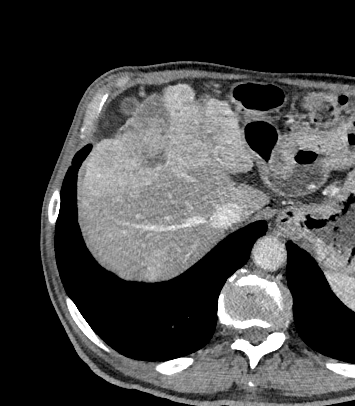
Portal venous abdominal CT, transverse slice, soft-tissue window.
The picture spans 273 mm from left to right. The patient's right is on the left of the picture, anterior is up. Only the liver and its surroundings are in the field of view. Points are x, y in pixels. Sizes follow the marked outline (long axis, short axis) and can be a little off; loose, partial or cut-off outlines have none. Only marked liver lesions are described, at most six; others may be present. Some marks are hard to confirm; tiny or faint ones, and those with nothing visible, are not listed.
Two marked liver lesions are seen on this slice. (1) 55 by 30 mm ovoid hypoattenuating lesion in the liver, at (149, 127). (2) Hyperattenuating lesion in the right hepatic lobe, abutting the liver capsule, at (150, 274). Lesion 1 is hypoattenuating to the liver parenchyma by about 30 HU (70 versus 100 HU). It enhances only in part, measuring from about 35 to 100 HU.